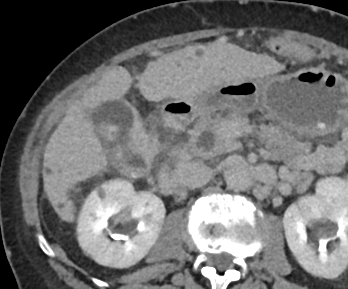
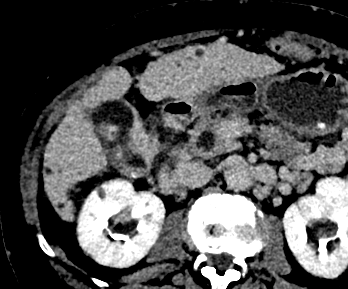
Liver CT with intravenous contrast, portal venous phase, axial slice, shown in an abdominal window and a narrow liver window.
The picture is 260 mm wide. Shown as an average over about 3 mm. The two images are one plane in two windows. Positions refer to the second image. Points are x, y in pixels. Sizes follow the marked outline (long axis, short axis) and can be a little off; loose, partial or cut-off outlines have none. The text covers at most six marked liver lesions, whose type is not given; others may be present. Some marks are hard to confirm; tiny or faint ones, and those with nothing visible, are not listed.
Description: Three focal liver lesions are marked on this slice. (1) 6 mm hypoattenuating focal lesion in the left hepatic lobe, at (199, 52). (2) 6 mm hypoattenuating lesion in the right liver lobe, posteriorly, at (60, 206). (3) Hypoattenuating lesion, 6 mm, in the right lobe, at (48, 171). All are too small to characterize.
Summary: Three liver lesions in both lobes, the largest 6 mm on this slice. All are hypoattenuating to the liver.